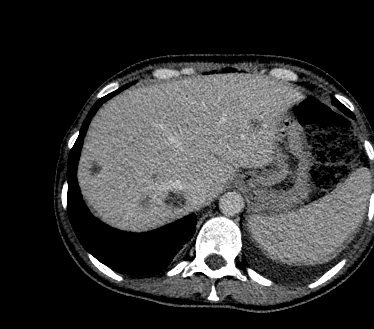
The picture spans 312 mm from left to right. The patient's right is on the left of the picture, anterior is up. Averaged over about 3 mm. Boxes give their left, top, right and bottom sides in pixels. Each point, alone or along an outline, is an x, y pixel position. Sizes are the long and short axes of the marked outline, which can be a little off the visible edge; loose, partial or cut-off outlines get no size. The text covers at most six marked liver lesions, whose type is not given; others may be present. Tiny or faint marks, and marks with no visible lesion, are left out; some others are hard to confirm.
Abdominal CT, axial slice, narrow liver window (level 80, width 200 HU).
- Findings: At least four marked liver lesions are seen on this slice. (1) 18 by 14 mm hypoattenuating lesion in the liver, outline (170, 191) (178, 192) (183, 195) (185, 199) (185, 204) (182, 207) (175, 208) (165, 203) (164, 199). (2) Hypoattenuating lesion, 12 by 11 mm, in the right lobe, outline (92, 161) (96, 162) (101, 168) (100, 171) (96, 174) (91, 174) (88, 170) (88, 165). (3) Round hypoattenuating focal lesion, 10 by 8 mm, in the left liver lobe, outline (255, 119) (260, 121) (261, 123) (258, 129) (253, 128) (250, 123) (251, 120). (4) Hypoattenuating focal lesion in the right lobe, at (144, 202). This slice passes near its lower end.
- Appearance: Lesion 1's attenuation is about 35 HU; the adjacent liver is about 95 HU. Its margin is well defined.
- Impression: Multiple liver lesions in both lobes, up to 1.8 cm here. All are hypoattenuating to the liver.